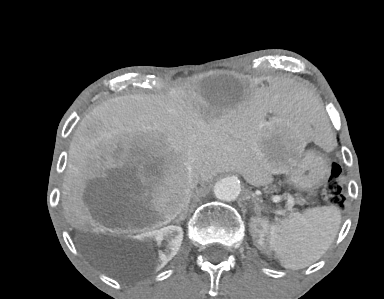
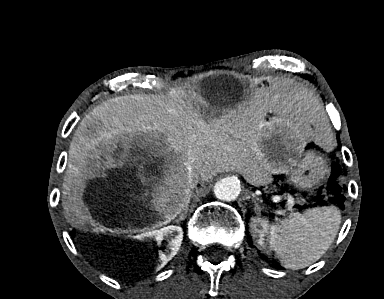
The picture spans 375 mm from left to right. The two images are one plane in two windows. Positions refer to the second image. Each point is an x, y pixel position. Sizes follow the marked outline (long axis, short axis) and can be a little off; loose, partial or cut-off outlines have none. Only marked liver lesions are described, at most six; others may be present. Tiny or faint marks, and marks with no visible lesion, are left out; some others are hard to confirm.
CT of the upper abdomen, portal venous phase, transverse slice, soft-tissue window, then liver window.
This slice shows four marked areas, which belong to three liver lesions. (1a) 117 x 96 mm hypoattenuating part mainly in the right lobe, at (132, 181). (2) Large poorly enhancing, hypoattenuating lesion in the left hepatic lobe, at (214, 93). It is larger on the slices below. (3) Rounded hypoattenuating lesion, 43 x 40 mm, in the left liver lobe, at (280, 147). (1b) 21 x 13 mm slightly hypoattenuating part in the right hepatic lobe, at (93, 129). Part 1a measures about 55 HU against about 100 HU in the liver around it. It is partially enhancing, ranging from about 20 to 90 HU.